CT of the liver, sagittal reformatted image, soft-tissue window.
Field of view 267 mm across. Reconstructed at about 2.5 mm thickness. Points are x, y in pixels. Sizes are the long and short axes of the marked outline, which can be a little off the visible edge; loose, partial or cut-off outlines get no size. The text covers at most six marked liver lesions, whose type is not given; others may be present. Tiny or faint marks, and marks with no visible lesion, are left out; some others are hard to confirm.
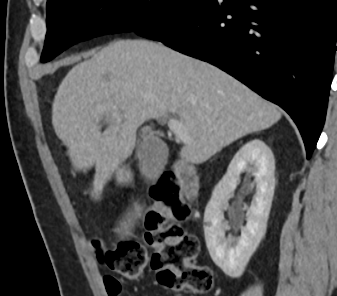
{"findings": "There is a hypoattenuating focal lesion in the liver, measuring about 9 mm.", "position": "It lies at (106, 76).", "impression": "Hypoattenuating focal lesion in the liver, 9 mm on this plane."}